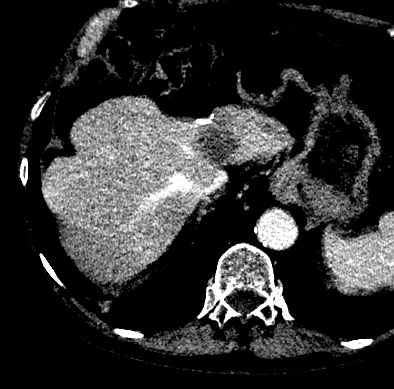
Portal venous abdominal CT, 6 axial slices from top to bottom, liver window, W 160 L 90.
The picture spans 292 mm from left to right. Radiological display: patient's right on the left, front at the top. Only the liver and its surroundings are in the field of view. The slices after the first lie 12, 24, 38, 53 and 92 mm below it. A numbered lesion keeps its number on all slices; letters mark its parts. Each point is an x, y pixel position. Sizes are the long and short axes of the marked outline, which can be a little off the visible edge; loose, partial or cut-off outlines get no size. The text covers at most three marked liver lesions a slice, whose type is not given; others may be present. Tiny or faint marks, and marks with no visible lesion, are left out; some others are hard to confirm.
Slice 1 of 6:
(1) A rounded hypoattenuating, poorly enhancing mass is seen mostly in the left hepatic lobe; it measures about 34 by 31 mm on this slice. Its attenuation is about 60 HU; the adjacent liver is about 105 HU.
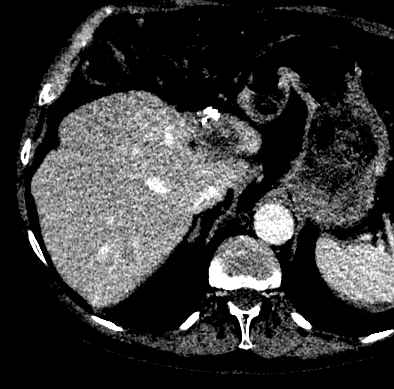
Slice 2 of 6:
(1) Hypoattenuating mass lesion mainly in the left lobe, about 40 by 31 mm. Its attenuation is about 55 HU; the adjacent liver is about 105 HU. It enhances only in part, measuring from about 20 to 85 HU.
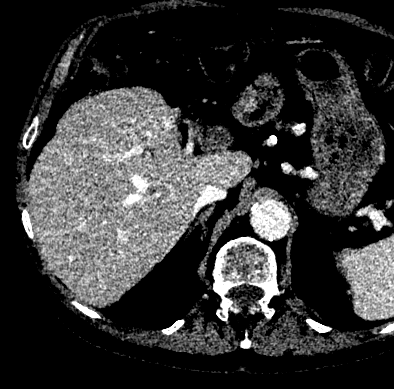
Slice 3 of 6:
(1) This slice shows a hypoattenuating, poorly enhancing focal lesion mainly in the left lobe, subcapsular, about 21 by 16 mm. It is hypoattenuating to the liver parenchyma by about 50 HU (50 versus 100 HU). It lies at (217, 138).
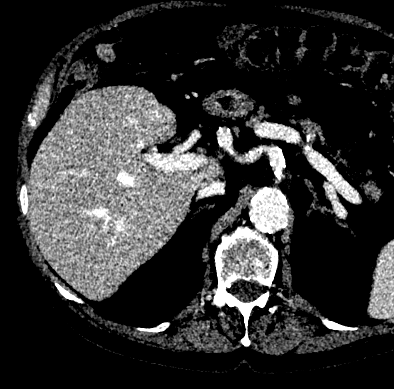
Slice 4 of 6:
No liver lesion is outlined on this slice. The liver measures about 105 HU.
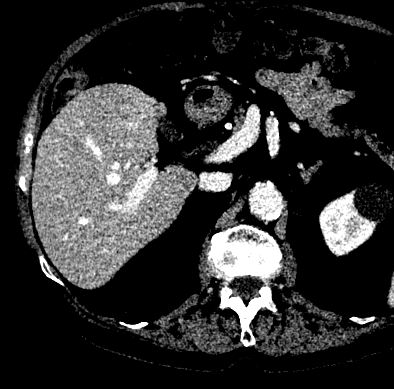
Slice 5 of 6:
No liver lesion is outlined on this slice. The liver measures about 100 HU.
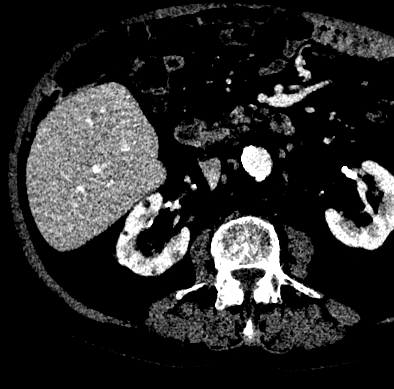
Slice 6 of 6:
(2) A hypoattenuating lesion is seen in the right hepatic lobe, toward the front; it measures about 6 mm on this slice. Position: (94, 115).
Impression: Two marked liver lesions are seen on these slices in both lobes. The largest spans 40 mm transverse, 36 mm anteroposterior and 39 mm craniocaudal, volume about 22 mL.